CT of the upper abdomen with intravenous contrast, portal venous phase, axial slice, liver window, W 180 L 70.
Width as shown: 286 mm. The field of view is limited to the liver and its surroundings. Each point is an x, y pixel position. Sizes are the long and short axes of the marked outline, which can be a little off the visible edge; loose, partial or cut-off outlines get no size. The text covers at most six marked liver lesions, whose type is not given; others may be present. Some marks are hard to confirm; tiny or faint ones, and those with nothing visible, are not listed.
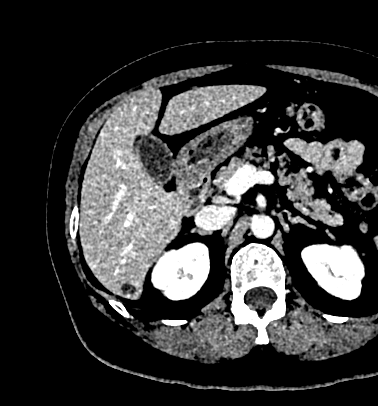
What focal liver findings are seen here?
There is a hypoattenuating lesion in the right hepatic lobe, posteriorly, measuring about 12 by 9 mm.
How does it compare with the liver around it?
It measures about 10 HU against about 95 HU in the liver around it. It is well circumscribed.
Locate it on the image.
Location on the image: (127, 289).